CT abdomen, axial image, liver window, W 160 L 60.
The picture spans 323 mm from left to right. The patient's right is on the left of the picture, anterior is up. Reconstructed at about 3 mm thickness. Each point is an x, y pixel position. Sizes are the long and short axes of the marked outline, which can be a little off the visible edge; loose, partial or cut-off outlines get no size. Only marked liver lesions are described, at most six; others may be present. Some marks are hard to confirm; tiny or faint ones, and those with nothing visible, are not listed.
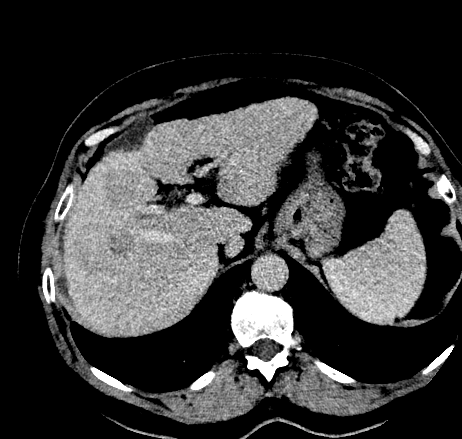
This slice shows two marked liver lesions. (1) 27 by 26 mm round faintly hypoattenuating lesion in the right lobe, at (120, 185). (2) 17 by 15 mm round hypoattenuating lesion in the right liver lobe, at (120, 244). Lesion 1's attenuation is about 75 HU; the adjacent liver is about 85 HU.